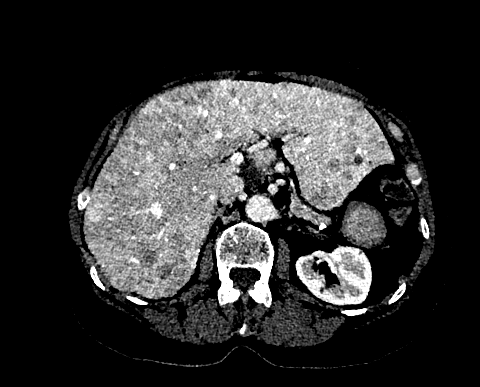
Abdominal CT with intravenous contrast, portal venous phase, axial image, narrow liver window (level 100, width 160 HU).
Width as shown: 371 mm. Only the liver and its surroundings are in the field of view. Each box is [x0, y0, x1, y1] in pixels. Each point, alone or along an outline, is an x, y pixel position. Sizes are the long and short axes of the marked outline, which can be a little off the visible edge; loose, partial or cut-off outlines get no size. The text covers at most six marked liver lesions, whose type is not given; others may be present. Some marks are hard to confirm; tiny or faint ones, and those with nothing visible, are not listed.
Findings: There are five marked areas on this slice; they are parts of four liver lesions. (1) Hypoattenuating mass, in the right liver lobe, posteriorly, at (175, 269). (2a) Hypoattenuating part in the left hepatic lobe, at (351, 147). (3) Faintly hypoattenuating focal lesion in the right liver lobe, at (108, 233). (2b) Hypoattenuating part, 0.9 cm, in the left hepatic lobe, within [352, 154, 362, 164]. (4) 0.4 cm hypoattenuating focal lesion in the left liver lobe, within [230, 91, 234, 95]. Lesion 4 is too small to characterize. Lesion 1 is hypoattenuating to the liver parenchyma by about 20 HU (100 versus 120 HU). Its outline is notched, as when neighboring lesions touch.
IMPRESSION: Multiple liver lesions in both lobes. All are hypoattenuating to the liver.